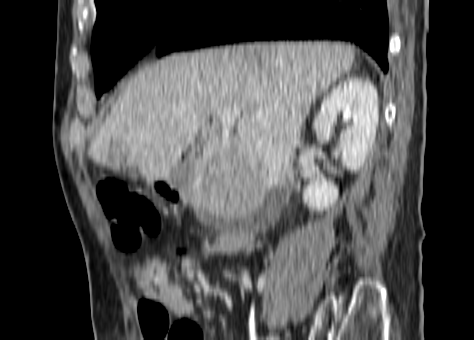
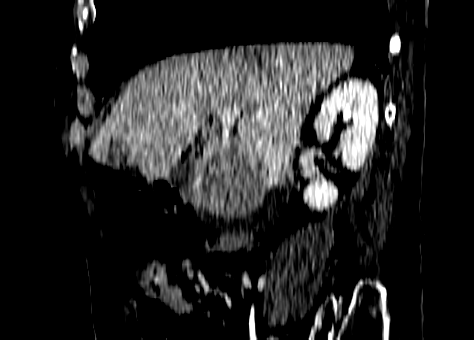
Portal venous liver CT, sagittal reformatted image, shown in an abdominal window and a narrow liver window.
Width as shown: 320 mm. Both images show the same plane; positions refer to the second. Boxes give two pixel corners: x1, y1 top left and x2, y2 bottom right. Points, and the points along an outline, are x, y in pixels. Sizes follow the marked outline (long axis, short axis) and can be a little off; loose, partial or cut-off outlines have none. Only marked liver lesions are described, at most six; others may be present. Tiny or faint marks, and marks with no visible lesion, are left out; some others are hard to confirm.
At least two marked liver lesions are seen on this plane. (1) Lobulated hypoattenuating mass, in the liver, at (230, 189). Only its margin lies in this plane. (2) Hypoattenuating lesion, 2.0 x 1.6 cm, in the liver, outline 109,141 124,141 129,152 129,158 126,165 114,165 113,162 108,162 105,154 105,148 107,147. Lesion 1 is hypoattenuating to the liver parenchyma by about 25 HU (90 versus 115 HU). It may consist of adjoining lesions.